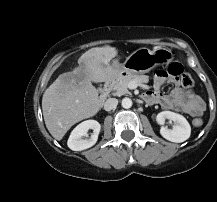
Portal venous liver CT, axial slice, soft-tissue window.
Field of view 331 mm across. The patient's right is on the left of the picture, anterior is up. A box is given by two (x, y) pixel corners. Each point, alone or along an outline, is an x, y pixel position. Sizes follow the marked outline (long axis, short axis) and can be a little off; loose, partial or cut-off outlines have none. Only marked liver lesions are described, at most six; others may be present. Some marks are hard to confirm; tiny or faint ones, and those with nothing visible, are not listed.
FINDINGS: One marked liver lesion appears as two separate parts on this slice. (1a) Large hypoattenuating part, mostly in the right hepatic lobe, subcapsular, at (78, 78). (1b) Hypoattenuating part mostly in the left hepatic lobe, at (114, 64). Part 1a measures about 65 HU against about 90 HU in the liver around it. It could be a cluster of lesions or two adjacent lesions that have merged.